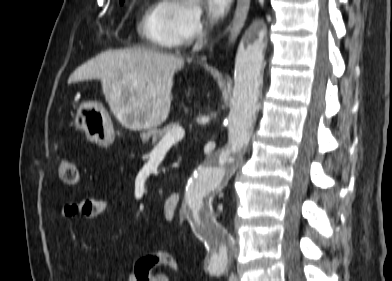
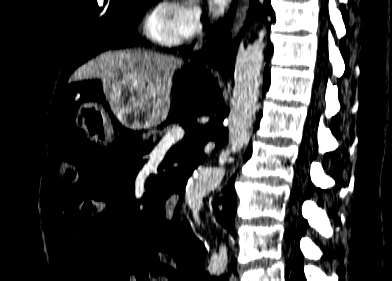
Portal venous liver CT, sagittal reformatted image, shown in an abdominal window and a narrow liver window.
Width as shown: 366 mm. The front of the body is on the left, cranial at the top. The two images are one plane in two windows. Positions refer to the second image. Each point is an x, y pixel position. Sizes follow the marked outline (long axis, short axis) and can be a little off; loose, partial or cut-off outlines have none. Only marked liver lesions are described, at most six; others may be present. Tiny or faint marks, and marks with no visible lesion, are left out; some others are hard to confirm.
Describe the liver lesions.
A large lobulated mass with heterogeneous contrast enhancement is seen in the left lobe.
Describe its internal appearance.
Its values run from about 65 to 130 HU. It could be a cluster of lesions or two adjacent lesions that have merged.
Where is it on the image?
Position: (141, 105).